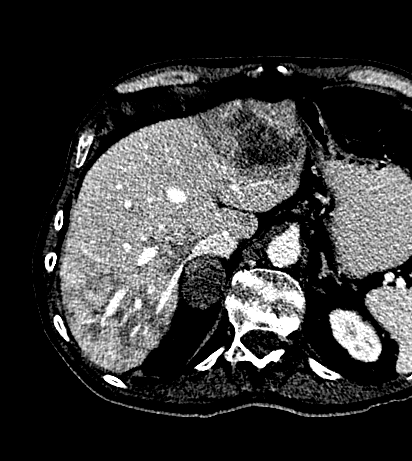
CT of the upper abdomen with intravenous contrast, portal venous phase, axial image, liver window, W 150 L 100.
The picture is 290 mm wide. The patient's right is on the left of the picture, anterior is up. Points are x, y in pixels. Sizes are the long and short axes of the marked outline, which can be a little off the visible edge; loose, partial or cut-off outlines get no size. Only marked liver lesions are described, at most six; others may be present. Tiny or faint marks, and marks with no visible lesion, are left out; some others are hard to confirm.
On this image: This slice shows a hypoattenuating lesion in the left lobe. Its attenuation is about 55 HU; the adjacent liver is about 105 HU. It enhances only in part, measuring from about 25 to 90 HU. It lies at (259, 148).
IMPRESSION: Hypoattenuating lesion in the left lobe.